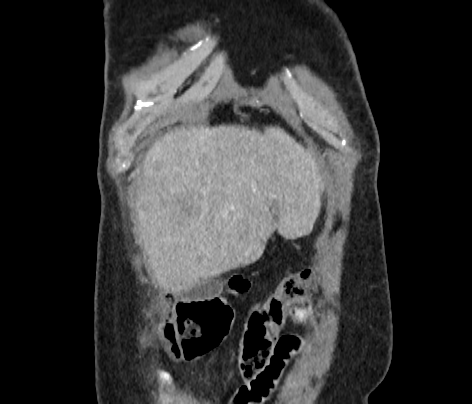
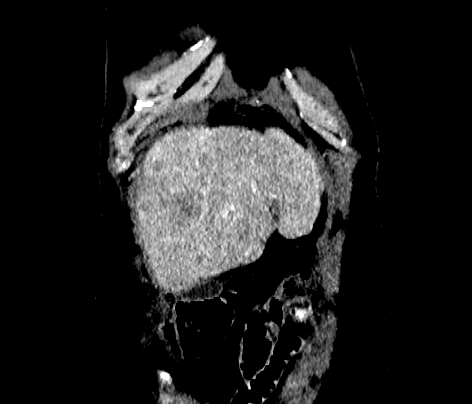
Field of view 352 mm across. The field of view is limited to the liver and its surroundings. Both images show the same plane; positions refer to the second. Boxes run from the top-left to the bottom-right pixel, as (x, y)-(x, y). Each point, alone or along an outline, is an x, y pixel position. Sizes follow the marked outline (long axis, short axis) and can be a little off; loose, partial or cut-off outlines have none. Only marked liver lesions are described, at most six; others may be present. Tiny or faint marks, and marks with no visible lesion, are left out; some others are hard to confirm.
Abdominal CT with intravenous contrast, portal venous phase, coronal reformatted image, shown in an abdominal window and a narrow liver window.
At least two marked liver lesions are seen on this plane. (1) Hypoattenuating lesion, 30 x 25 mm, in the left hepatic lobe, within (170, 189)-(202, 224). (2) Hypoattenuating lesion, in the liver, at (157, 166). This plane passes near its edge. Lesion 1 measures about 85 HU against about 105 HU in the liver around it.